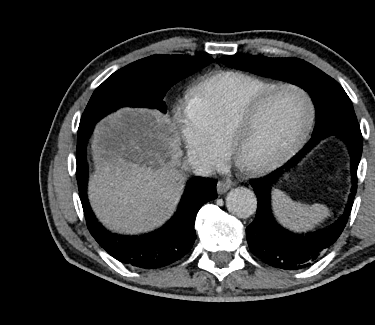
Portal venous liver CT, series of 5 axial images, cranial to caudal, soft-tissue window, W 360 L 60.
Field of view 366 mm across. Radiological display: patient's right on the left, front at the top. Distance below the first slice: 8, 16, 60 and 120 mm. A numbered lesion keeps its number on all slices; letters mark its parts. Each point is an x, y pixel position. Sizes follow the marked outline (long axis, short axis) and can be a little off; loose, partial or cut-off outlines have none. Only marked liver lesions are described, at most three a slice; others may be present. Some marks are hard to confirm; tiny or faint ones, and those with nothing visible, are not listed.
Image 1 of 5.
(1) Oval poorly enhancing, hypoattenuating mass lesion mostly in the right hepatic lobe, about 89 x 58 mm. It measures about 35 HU against about 75 HU in the liver around it.
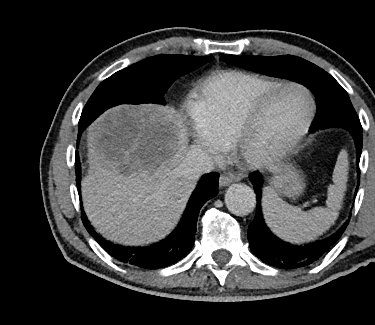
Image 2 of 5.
(1) This slice shows a poorly enhancing, hypoattenuating lesion mostly in the right hepatic lobe, subcapsular, about 95 x 69 mm. It is hypoattenuating to the liver parenchyma by about 40 HU (45 versus 85 HU).
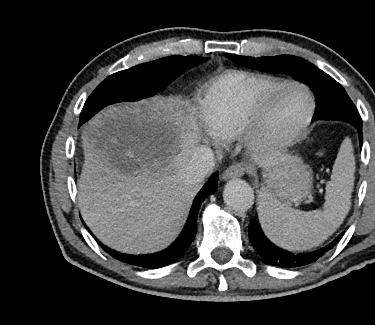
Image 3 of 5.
(1) A large poorly enhancing, hypoattenuating mass is seen mostly in the right hepatic lobe. It is hypoattenuating to the liver parenchyma by about 35 HU (40 versus 75 HU). Location on the image: (131, 140).
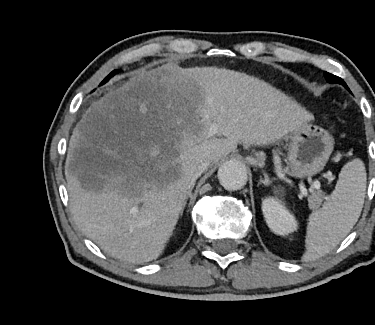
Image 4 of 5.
(1) There is a poorly enhancing, hypoattenuating mass lesion mostly in the right hepatic lobe, measuring about 156 x 108 mm. Its attenuation is about 40 HU; the adjacent liver is about 90 HU.
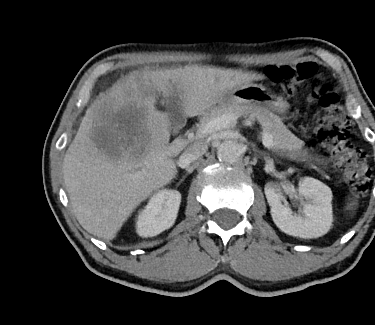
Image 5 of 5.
(1) Large lobulated hypoattenuating, poorly enhancing mass in the right lobe. This slice passes near its lower end. Its attenuation is about 50 HU; the adjacent liver is about 85 HU. It could be a cluster of lesions or two adjacent lesions that have merged. Position: (121, 132).
Conclusion: One liver lesion is marked in the scan in the right lobe.